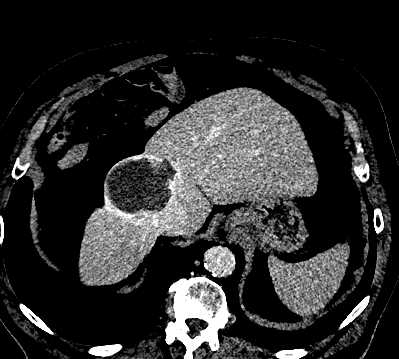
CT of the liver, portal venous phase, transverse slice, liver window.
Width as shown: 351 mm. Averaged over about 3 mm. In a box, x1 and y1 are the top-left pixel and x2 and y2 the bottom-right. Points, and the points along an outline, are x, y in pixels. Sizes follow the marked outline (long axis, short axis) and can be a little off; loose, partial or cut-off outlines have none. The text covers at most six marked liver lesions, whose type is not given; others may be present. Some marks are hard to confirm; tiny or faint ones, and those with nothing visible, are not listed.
On this image: There is a hypoattenuating, poorly enhancing lesion in the liver, measuring about 6.3 x 4.9 cm. It measures about 45 HU against about 130 HU in the liver around it. It is well circumscribed. Its outline runs through 141,159 145,159 156,164 160,163 167,164 174,170 174,174 168,182 168,188 170,194 165,205 159,210 142,209 136,212 127,212 117,208 108,198 106,189 107,176 116,166 127,161.
Conclusion: Hypoattenuating, poorly enhancing lesion in the liver, 6.3 cm on this slice.